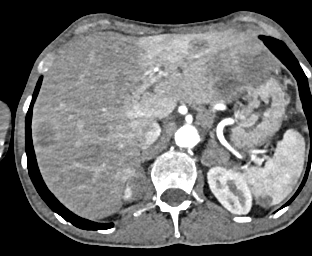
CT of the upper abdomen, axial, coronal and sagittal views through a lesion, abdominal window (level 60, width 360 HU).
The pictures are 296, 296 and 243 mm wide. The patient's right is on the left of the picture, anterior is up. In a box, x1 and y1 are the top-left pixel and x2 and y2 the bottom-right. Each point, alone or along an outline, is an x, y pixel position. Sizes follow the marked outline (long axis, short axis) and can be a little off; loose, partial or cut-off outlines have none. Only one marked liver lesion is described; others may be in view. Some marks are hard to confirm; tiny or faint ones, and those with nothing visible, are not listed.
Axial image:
There is a hypoattenuating lesion in the right hepatic lobe, measuring about 25 x 19 mm. Its attenuation is about 60 HU; the adjacent liver is about 90 HU. Outline: 42,122 49,123 53,127 55,133 54,134 54,142 47,147 40,146 37,144 36,141 35,130 37,126.
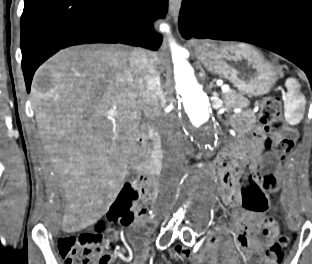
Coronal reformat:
24 x 19 mm. Outline: 43,68 46,68 47,70 49,70 54,79 54,85 46,92 39,91 35,85 35,78.
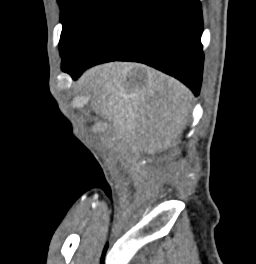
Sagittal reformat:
27 x 22 mm. Its edge follows 132,68 142,68 146,73 148,78 147,84 145,86 143,86 141,89 128,93 122,86 122,82 126,74.
Impression: The lesion has a longest axial diameter of 25 mm over all slices, spans 24 mm from top to bottom and holds about 5.9 mL.